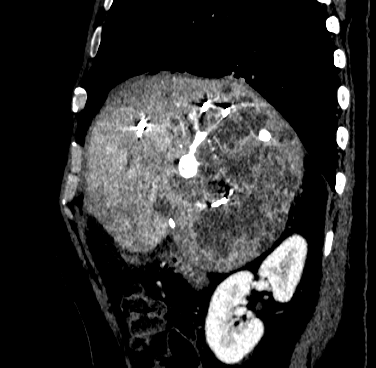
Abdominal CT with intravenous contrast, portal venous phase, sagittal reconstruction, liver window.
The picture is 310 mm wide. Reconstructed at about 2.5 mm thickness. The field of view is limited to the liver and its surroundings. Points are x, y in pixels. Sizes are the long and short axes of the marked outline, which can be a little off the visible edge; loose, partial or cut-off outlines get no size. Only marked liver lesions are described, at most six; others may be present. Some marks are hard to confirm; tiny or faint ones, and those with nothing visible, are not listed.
- Findings: This plane shows two marked liver lesions. (1) Large heterogeneous mass lesion, in the right lobe, subcapsular, at (245, 168). (2) Hypoattenuating, poorly enhancing lesion, 17 by 15 mm, in the liver, at (163, 207).
- Appearance: Lesion 1 is heterogeneous, ranging from about 40 to 200 HU. A markedly hyperattenuating focus of over 1000 HU lies within it.
- Impression: Two liver lesions on this plane.